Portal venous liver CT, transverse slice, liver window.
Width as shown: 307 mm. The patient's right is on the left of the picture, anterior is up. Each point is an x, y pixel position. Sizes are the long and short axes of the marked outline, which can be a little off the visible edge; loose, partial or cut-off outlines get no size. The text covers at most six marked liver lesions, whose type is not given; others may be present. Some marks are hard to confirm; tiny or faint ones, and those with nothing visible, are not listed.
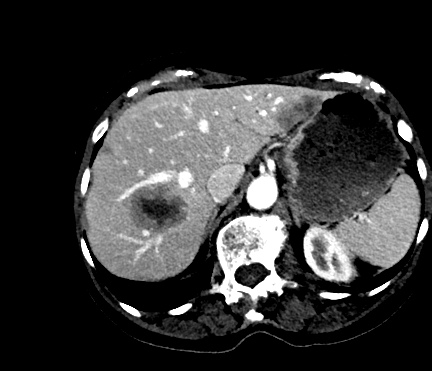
FINDINGS: Two focal liver lesions are marked on this slice. (1) Hypoattenuating lesion, 42 x 35 mm, in the right liver lobe, at (158, 207). (2) Hypoattenuating mass in the left liver lobe, at (290, 118). Lesion 1's attenuation is about 70 HU; the adjacent liver is about 115 HU. It enhances only in part, measuring from about 25 to 95 HU.
Conclusion: Multiple liver lesions in both lobes.